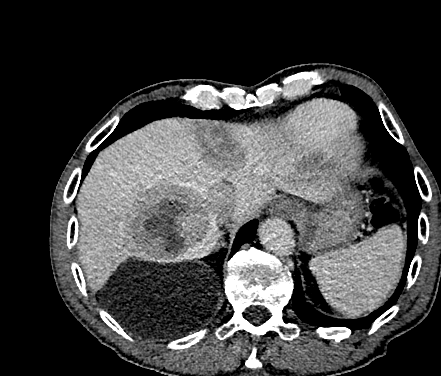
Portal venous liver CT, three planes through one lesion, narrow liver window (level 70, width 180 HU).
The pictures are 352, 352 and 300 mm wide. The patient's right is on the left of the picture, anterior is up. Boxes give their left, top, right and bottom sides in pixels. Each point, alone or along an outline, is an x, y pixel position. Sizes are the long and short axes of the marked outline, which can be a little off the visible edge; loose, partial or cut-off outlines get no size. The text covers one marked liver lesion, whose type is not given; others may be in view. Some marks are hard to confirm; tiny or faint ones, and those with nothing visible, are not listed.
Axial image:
There is a round hypoattenuating mass mainly in the right lobe, measuring about 66 by 59 mm. It measures about 65 HU against about 100 HU in the liver around it. It is partially enhancing, ranging from about 30 to 90 HU. It lies within left=128, top=185, right=209, bottom=258.
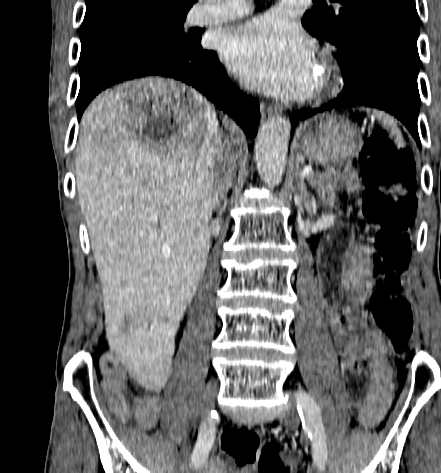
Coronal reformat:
70 by 61 mm. It lies within left=125, top=83, right=208, bottom=159.
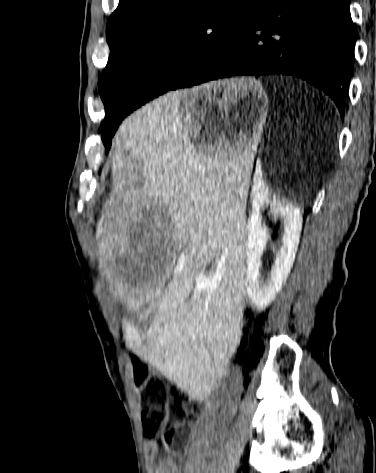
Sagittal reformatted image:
70 by 68 mm. It lies within left=179, top=83, right=263, bottom=159.
Impression: The lesion has a longest axial diameter of 73 mm over all slices, spans 64 mm from top to bottom and holds about 150 mL.